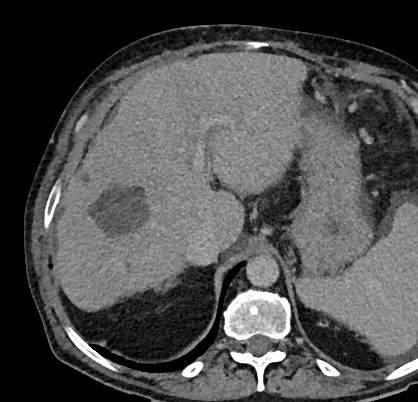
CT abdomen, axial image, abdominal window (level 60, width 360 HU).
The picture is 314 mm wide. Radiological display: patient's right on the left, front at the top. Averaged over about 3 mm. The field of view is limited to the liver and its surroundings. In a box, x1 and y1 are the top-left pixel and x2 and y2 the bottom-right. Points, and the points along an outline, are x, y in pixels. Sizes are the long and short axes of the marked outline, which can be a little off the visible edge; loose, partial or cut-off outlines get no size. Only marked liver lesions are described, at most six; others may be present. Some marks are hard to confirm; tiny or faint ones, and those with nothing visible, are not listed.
- Findings: Two focal liver lesions are marked on this slice. (1) Round hypoattenuating lesion, 4.6 x 3.9 cm, in the right liver lobe, within x1=89 y1=185 x2=149 y2=236. (2) 0.8 x 0.6 cm hypoattenuating focal lesion in the right hepatic lobe, within x1=80 y1=174 x2=89 y2=182. Lesion 2 is too small to characterize.
- Appearance: Lesion 1's attenuation is about 10 HU; the adjacent liver is about 60 HU.
- Impression: Two liver lesions in the right lobe, the largest 4.6 cm on this slice.